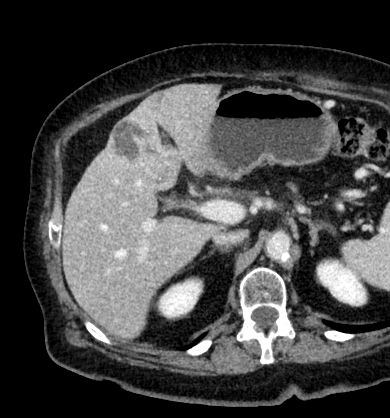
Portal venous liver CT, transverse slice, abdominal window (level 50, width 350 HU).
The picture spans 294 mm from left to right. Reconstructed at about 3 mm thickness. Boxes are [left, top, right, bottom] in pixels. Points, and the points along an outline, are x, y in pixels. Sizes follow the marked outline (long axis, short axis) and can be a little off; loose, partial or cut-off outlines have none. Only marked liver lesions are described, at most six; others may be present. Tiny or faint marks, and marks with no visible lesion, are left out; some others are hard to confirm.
FINDINGS: There is a round hypoattenuating mass lesion in the right liver lobe, toward the front, subcapsular, measuring about 30 by 25 mm. It is hypoattenuating to the liver parenchyma by about 80 HU (45 versus 125 HU). It is partially enhancing, ranging from about 25 to 100 HU. It is well circumscribed. Position: [112, 121, 144, 160].
IMPRESSION: Round hypoattenuating mass lesion, 3.0 cm, in the right liver lobe.